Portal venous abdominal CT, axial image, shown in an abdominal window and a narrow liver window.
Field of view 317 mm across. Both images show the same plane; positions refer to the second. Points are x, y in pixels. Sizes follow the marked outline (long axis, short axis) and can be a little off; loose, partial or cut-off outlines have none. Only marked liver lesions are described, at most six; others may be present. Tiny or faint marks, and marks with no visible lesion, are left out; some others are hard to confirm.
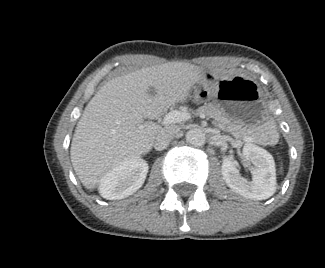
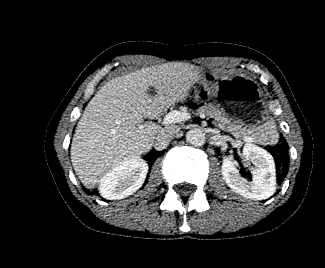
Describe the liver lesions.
There is a round poorly enhancing, hypoattenuating lesion in the liver, measuring about 1.2 x 1.1 cm.
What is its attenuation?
It is hypoattenuating to the liver parenchyma by about 55 HU (45 versus 100 HU). Its margin is well defined.
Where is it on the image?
It lies at (151, 91).